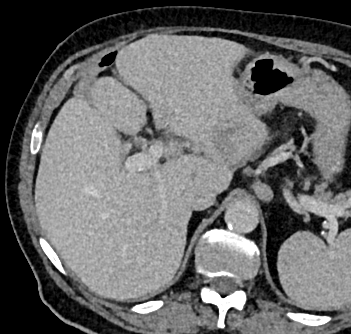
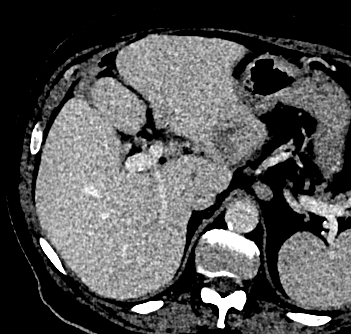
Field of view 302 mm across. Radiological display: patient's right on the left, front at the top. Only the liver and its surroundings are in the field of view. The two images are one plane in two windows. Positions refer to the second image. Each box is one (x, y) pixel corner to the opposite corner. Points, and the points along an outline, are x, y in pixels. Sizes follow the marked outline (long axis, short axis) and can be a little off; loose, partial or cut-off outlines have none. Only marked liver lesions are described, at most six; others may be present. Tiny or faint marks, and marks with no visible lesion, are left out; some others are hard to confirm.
CT of the upper abdomen, axial image, soft-tissue window, then liver window.
On this image: Two marked liver lesions are seen on this slice. (1) Mildly hypoattenuating mass lesion, in the left lobe, at (233, 139). This slice passes near its lower end. (2) Hypoattenuating lesion in the liver, at (193, 175). This slice passes near its upper end. Lesion 1 measures about 85 HU against about 100 HU in the liver around it.
Conclusion: Multiple liver lesions.